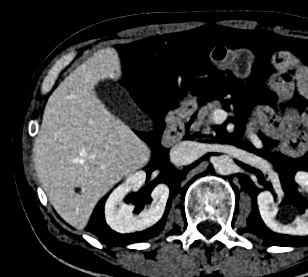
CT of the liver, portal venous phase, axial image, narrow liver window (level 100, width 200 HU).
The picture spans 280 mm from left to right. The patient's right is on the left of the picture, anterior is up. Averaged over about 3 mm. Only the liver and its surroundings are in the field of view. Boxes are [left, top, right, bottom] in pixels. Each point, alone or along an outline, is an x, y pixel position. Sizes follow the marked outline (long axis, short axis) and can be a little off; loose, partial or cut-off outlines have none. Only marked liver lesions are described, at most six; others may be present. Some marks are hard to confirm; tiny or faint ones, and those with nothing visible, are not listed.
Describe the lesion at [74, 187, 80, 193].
Hypoattenuating focal lesion in the right liver lobe, toward the back, about 7 mm. At this size it is too small to characterize.
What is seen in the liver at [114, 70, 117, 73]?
Hypoattenuating lesion in the liver, about 4 mm. It is too small to characterize.